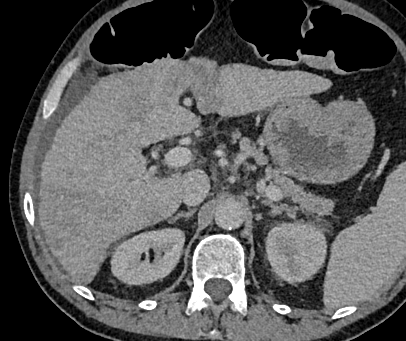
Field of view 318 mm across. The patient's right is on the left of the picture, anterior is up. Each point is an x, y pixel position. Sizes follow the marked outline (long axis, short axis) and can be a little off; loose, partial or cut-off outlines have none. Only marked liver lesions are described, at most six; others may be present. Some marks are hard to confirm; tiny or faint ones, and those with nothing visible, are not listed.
Liver CT with intravenous contrast, portal venous phase, axial slice, abdominal window (level 50, width 350 HU).
Findings: There is a hypoattenuating mass in the left lobe, subcapsular. Its attenuation is about 55 HU; the adjacent liver is about 75 HU. It may consist of adjoining lesions. It lies at (203, 83).
Conclusion: Hypoattenuating mass in the left lobe on this slice.